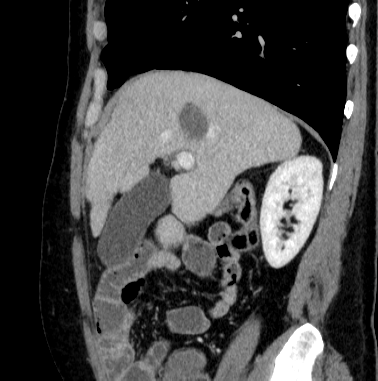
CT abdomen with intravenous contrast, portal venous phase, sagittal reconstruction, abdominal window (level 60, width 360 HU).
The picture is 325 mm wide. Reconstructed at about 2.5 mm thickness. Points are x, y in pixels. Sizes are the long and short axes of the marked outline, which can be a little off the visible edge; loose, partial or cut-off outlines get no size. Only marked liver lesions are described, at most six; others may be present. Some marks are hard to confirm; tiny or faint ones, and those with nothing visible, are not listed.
Findings: There is an ovoid poorly enhancing, hypoattenuating lesion in the right liver lobe, measuring about 3.4 x 2.4 cm. It measures about 35 HU against about 115 HU in the liver around it.
IMPRESSION: Ovoid poorly enhancing, hypoattenuating lesion in the right liver lobe, 3.4 cm on this plane.